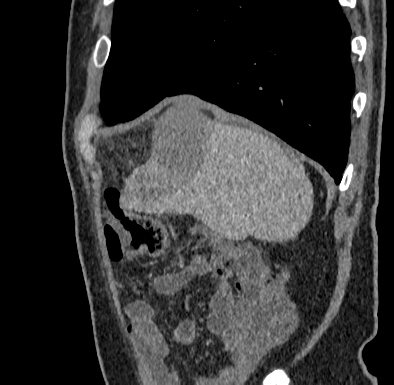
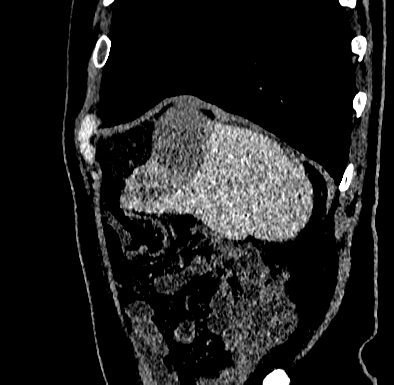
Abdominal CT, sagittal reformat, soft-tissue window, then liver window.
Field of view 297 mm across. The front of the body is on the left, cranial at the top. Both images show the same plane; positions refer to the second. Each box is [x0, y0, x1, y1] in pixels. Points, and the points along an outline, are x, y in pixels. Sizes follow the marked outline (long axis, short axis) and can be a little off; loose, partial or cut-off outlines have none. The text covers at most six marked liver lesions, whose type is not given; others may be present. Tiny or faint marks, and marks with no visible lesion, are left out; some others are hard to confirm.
On this image: This plane shows two marked areas that join into one lesion outside it. (1a) Oval hypoattenuating part, 58 x 40 mm, in the right hepatic lobe, outline 178,110 196,110 199,114 202,115 211,129 209,138 202,146 203,159 201,165 199,169 184,185 180,185 179,183 169,178 164,168 159,166 156,162 155,154 155,138 159,123 174,111. (1b) Hypoattenuating part in the right lobe, at (144, 189). Part 1a measures about 40 HU against about 75 HU in the liver around it.